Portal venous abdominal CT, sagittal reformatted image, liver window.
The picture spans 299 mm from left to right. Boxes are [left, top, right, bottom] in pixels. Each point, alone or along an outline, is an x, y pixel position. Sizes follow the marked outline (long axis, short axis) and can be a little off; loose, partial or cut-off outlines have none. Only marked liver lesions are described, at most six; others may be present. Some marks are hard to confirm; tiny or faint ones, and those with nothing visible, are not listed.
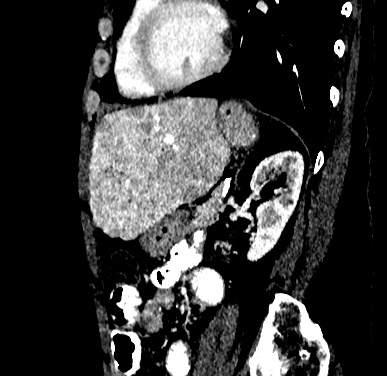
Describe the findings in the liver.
There are at least four marked areas on this plane; they are parts of at least three liver lesions. (1a) Hypoattenuating part, 14 by 11 mm, in the left hepatic lobe, within [139, 115, 152, 131]. (1b) Oval hypoattenuating part, 11 by 9 mm, in the left liver lobe, within [130, 107, 143, 118]. (2) 10 by 9 mm round hypoattenuating lesion in the left liver lobe, within [103, 167, 113, 177]. (3) Hypoattenuating focal lesion, in the left hepatic lobe, at (145, 143).
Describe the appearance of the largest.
Part 1a measures about 100 HU against about 135 HU in the liver around it.